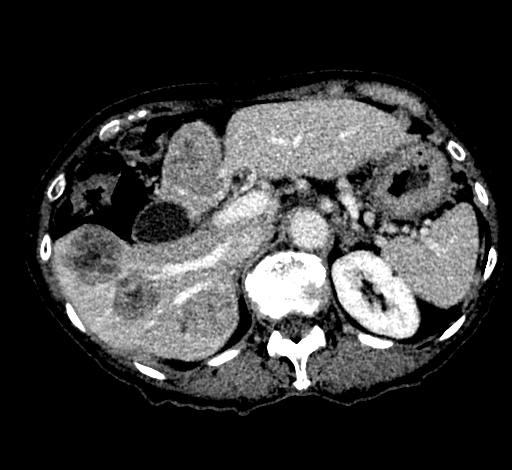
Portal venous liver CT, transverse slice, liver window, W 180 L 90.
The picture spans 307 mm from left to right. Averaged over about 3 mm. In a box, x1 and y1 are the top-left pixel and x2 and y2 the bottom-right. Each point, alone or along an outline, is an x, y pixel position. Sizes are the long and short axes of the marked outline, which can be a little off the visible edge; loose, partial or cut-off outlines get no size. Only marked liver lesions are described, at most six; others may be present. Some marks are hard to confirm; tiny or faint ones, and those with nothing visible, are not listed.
Three marked liver lesions are seen on this slice. (1) Lobulated hypoattenuating mass lesion, 6.5 x 3.3 cm overall, in the right liver lobe, outline 88,228 101,229 118,241 121,246 120,276 136,274 149,281 157,290 158,302 145,316 126,319 114,312 112,308 116,290 114,279 88,284 83,282 66,265 64,256 73,237. (2) 4.3 x 3.3 cm slightly hypoattenuating mass in the liver, outline 194,126 202,127 210,134 220,156 218,173 222,180 222,186 218,192 212,195 200,195 184,190 172,183 167,176 168,162 175,145 184,138 188,129. (3) Slightly hypoattenuating mass lesion, mostly in the right hepatic lobe, at (211, 312). Lesion 1's attenuation is about 70 HU; the adjacent liver is about 115 HU. It is partially enhancing, ranging from about 35 to 100 HU. It could be a cluster of lesions or two adjacent lesions that have merged.